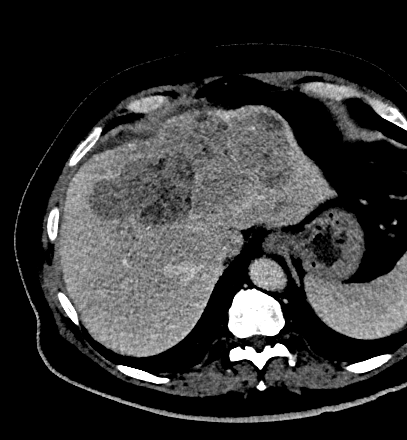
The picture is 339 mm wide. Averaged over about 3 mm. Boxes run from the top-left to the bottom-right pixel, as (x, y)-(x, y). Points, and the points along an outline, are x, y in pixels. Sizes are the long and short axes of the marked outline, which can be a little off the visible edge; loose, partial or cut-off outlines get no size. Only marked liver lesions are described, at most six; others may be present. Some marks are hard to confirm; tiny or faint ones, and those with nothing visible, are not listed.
Liver CT, portal venous phase, transverse slice, narrow liver window (level 90, width 200 HU).
- Findings: Hypoattenuating mass lesion in the liver, about 17.8 x 8.0 cm.
- Appearance: It is hypoattenuating to the liver parenchyma by about 25 HU (70 versus 95 HU).
- Position: (88, 110)-(292, 226).
- Impression: Hypoattenuating mass lesion in the liver, 17.8 cm on this slice.